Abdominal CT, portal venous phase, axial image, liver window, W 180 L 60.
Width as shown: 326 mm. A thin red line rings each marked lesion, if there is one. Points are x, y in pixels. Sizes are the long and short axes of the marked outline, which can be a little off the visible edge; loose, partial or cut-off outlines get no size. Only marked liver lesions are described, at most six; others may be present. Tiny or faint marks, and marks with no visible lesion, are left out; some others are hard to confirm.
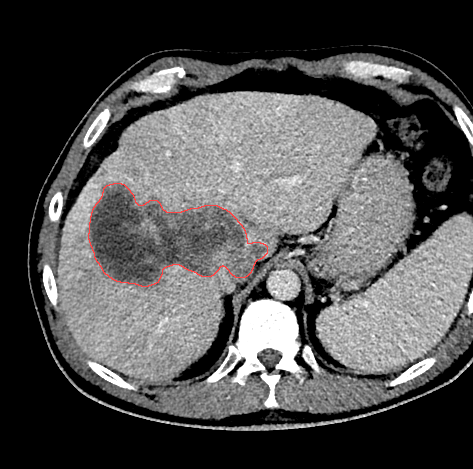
Description: This slice shows a lobulated hypoattenuating, poorly enhancing lesion mainly in the right lobe, about 123 by 62 mm overall. It measures about 35 HU against about 85 HU in the liver around it. It could be a cluster of lesions or two adjacent lesions that have merged.
Summary: Lobulated hypoattenuating, poorly enhancing lesion mainly in the right lobe, 12.3 cm on this slice.